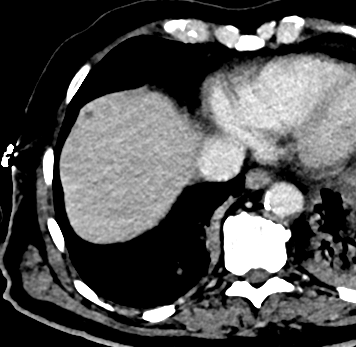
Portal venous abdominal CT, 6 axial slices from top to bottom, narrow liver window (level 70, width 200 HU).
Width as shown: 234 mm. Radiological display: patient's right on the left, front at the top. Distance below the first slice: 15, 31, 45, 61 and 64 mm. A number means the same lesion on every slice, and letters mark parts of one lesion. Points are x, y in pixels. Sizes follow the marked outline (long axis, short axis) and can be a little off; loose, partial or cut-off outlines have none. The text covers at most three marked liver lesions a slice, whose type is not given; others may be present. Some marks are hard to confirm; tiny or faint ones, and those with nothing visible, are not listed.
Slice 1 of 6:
(1) Hypoattenuating focal lesion in the right hepatic lobe, anteriorly, about 0.6 cm. At this size it is too small to characterize. It lies at (88, 114).
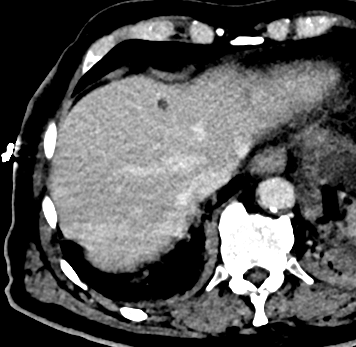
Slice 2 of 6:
(2) Hypoattenuating lesion in the liver, about 0.8 cm. At this size it is too small to characterize. Location on the image: (162, 103).
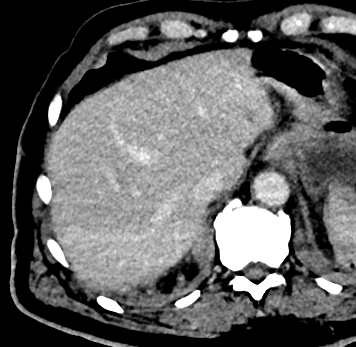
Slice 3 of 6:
(3) This slice shows a hypoattenuating focal lesion in the liver, about 0.6 cm. At this size it is too small to characterize. Position: (249, 116).
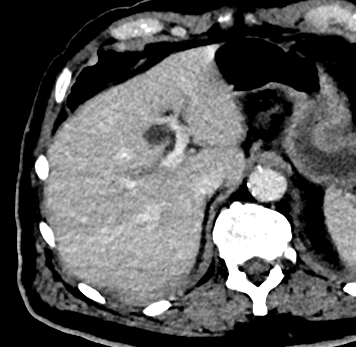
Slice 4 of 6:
(4) A hypoattenuating lesion is seen in the right hepatic lobe; it measures about 1.7 x 1.4 cm on this slice. It is hypoattenuating to the liver parenchyma by about 80 HU (20 versus 100 HU). It is well circumscribed.
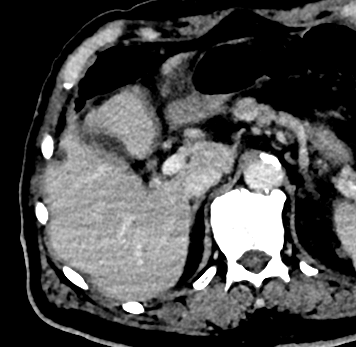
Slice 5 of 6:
(5) Hypoattenuating lesion in the right hepatic lobe, about 1.0 x 0.8 cm. It is hypoattenuating to the liver parenchyma by about 75 HU (25 versus 100 HU). Location on the image: (60, 156).
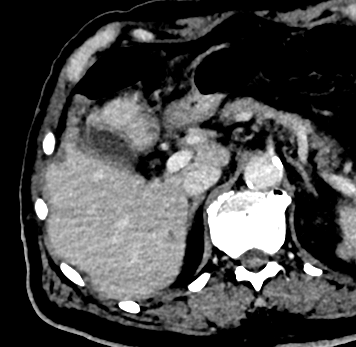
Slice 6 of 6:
Two focal liver lesions are marked on this slice. (5) Poorly enhancing, hypoattenuating lesion, 1.0 x 0.8 cm, in the right liver lobe, at (60, 157). (6) 0.6 cm hypoattenuating lesion in the right hepatic lobe, posteriorly, at (171, 235). At this size, lesion 6 is too small to characterize. Lesion 5 measures about 55 HU against about 100 HU in the liver around it.
Impression: The scan holds six marked liver lesions. The largest spans 18 mm transverse, 14 mm anteroposterior and 17 mm craniocaudal, volume about 2 mL.